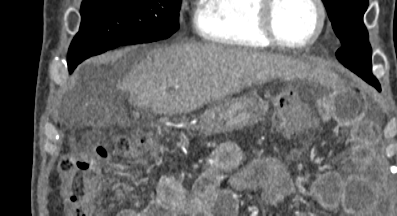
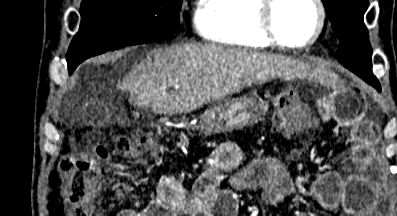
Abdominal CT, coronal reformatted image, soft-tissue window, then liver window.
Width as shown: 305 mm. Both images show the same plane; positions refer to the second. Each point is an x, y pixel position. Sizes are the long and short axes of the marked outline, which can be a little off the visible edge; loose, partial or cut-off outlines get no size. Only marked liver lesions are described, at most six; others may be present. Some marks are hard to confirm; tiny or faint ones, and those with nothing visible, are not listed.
- Findings: There is a hypoattenuating lesion in the left liver lobe.
- Position: It lies at (169, 87).
- Impression: Hypoattenuating lesion in the left liver lobe.